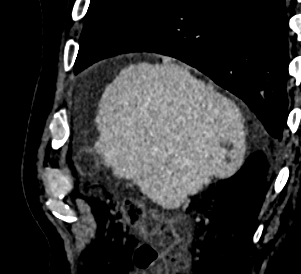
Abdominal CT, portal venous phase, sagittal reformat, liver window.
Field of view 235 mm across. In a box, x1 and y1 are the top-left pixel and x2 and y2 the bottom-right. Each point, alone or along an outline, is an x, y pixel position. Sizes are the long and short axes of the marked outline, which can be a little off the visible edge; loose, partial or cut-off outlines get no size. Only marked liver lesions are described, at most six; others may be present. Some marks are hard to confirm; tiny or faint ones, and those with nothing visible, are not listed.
- Findings: Two marked liver lesions are seen on this plane. (1) 1.2 x 0.8 cm ovoid hypoattenuating, poorly enhancing lesion in the right hepatic lobe, toward the back, within x1=220 y1=141 x2=234 y2=151. (2) Hypoattenuating focal lesion, 0.6 cm, in the right hepatic lobe, posteriorly, within x1=224 y1=156 x2=231 y2=163. At this size, lesion 2 is too small to characterize.
- Appearance: Lesion 1 measures about 45 HU against about 95 HU in the liver around it.
- Impression: Two liver lesions in the right lobe, the largest 1.2 cm on this plane.